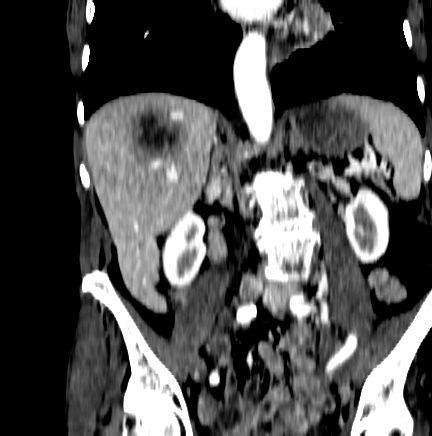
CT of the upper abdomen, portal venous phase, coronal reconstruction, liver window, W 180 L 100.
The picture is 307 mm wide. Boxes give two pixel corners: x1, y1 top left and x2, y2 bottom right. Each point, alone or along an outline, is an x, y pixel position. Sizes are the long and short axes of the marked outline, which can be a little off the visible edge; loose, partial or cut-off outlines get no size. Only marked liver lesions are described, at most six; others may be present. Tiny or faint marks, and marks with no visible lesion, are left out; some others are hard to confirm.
This plane shows a hypoattenuating lesion in the right hepatic lobe, about 41 by 36 mm. It measures about 60 HU against about 115 HU in the liver around it. It enhances only in part, measuring from about 25 to 90 HU. It lies within x1=130 y1=109 x2=185 y2=157.